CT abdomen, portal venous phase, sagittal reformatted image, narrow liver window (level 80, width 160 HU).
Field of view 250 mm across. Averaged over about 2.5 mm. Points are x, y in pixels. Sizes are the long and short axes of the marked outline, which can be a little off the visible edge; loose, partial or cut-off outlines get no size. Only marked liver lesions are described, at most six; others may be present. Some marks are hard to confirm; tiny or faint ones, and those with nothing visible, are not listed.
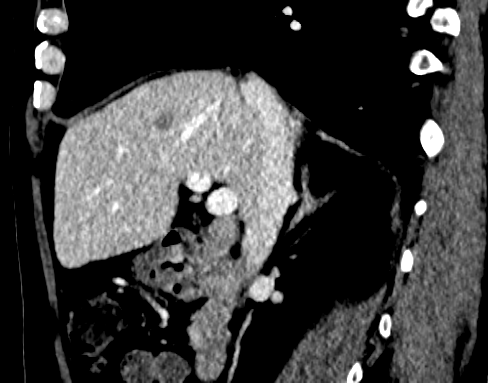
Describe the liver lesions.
A hypoattenuating lesion is seen in the liver; it measures about 9 by 7 mm on this plane. It is too small to characterize.
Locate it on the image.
Position: (164, 121).